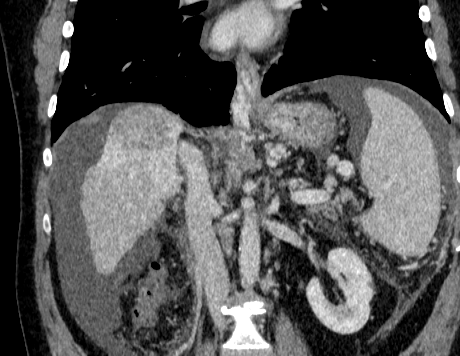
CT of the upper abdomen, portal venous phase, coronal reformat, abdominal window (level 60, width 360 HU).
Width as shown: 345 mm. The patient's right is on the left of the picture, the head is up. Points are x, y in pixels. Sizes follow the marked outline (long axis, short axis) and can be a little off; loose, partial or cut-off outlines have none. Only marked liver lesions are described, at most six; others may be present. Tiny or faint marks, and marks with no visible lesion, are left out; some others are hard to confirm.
Ovoid hypoattenuating mass in the right lobe, abutting the liver capsule, about 48 x 34 mm. It measures about 90 HU against about 130 HU in the liver around it.